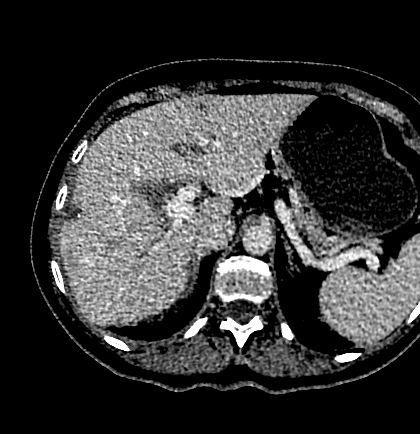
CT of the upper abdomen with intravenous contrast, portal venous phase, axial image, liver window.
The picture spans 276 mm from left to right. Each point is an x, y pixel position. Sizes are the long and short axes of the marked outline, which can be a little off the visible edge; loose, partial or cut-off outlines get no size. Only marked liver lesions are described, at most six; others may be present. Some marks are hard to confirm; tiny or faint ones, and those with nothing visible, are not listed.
Findings: A hypoattenuating lesion is seen in the right hepatic lobe; it measures about 8 mm on this slice. It is too small to characterize. Position: (72, 213).
Conclusion: Hypoattenuating lesion, 8 mm, in the right hepatic lobe.